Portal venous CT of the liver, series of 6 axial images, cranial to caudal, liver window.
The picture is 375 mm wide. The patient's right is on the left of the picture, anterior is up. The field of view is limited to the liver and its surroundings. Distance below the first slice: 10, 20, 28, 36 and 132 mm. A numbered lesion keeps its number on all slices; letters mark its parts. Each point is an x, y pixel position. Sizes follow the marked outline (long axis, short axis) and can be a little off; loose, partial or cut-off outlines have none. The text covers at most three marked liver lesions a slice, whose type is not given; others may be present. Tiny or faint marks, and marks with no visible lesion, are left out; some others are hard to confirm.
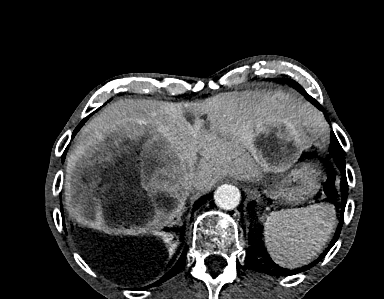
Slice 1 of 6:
At least three marked liver lesions are seen on this slice. (1) Hypoattenuating mass, 11.6 x 10.6 cm, mainly in the right lobe, at (131, 180). (2) Poorly enhancing, hypoattenuating lesion, 4.6 x 3.7 cm, in the left hepatic lobe, at (274, 143). (3) Hypoattenuating lesion, in the left lobe, at (194, 116). Lesion 1 measures about 55 HU against about 95 HU in the liver around it. It is partially enhancing, ranging from about 20 to 90 HU.
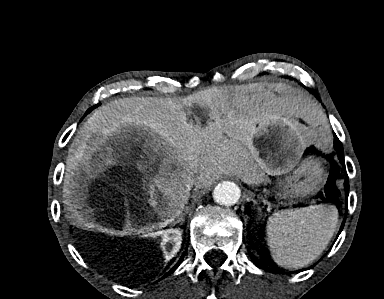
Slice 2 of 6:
Three focal liver lesions are marked on this slice. (1) 11.6 x 10.4 cm round hypoattenuating lesion mainly in the right lobe, at (131, 180). (2) Rounded hypoattenuating, poorly enhancing lesion, 4.8 x 4.8 cm, in the left hepatic lobe, at (278, 146). (3) Hypoattenuating lesion, 2.8 x 2.3 cm, in the left lobe, at (197, 115). Lesion 1 measures about 55 HU against about 100 HU in the liver around it. It is partially enhancing, ranging from about 15 to 90 HU.
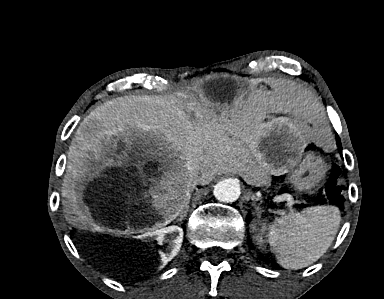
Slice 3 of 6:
This slice shows at least four marked liver lesions. (1) Rounded hypoattenuating lesion, 11.7 x 10.0 cm, mostly in the right hepatic lobe, at (134, 180). (2) 4.6 x 4.3 cm rounded hypoattenuating mass in the left hepatic lobe, at (280, 147). (4) Hypoattenuating, poorly enhancing lesion, in the left liver lobe, at (217, 89). It is larger on the slices below. Lesion 1's attenuation is about 55 HU; the adjacent liver is about 100 HU. It is partially enhancing, ranging from about 15 to 90 HU.
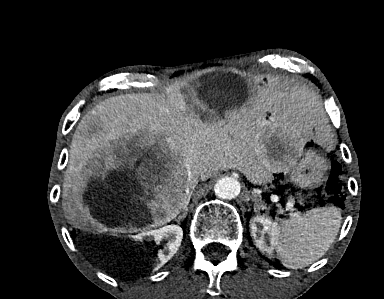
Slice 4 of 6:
This slice shows four marked areas, which belong to three liver lesions. (1a) 11.5 x 9.3 cm hypoattenuating part mostly in the right hepatic lobe, at (129, 183). (4) Large poorly enhancing, hypoattenuating mass lesion in the left lobe, at (217, 90). This slice passes near its upper end. (2) Rounded hypoattenuating mass lesion, 4.0 x 3.4 cm, in the left lobe, at (280, 147). Part 1a measures about 55 HU against about 100 HU in the liver around it. It enhances only in part, measuring from about 20 to 90 HU.
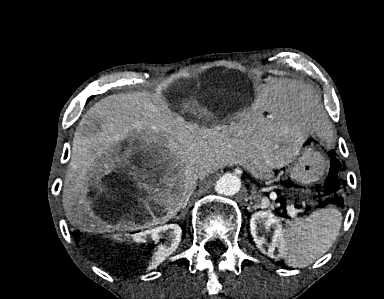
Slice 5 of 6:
This slice shows four marked areas, which belong to three liver lesions. (1a) 10.3 x 8.8 cm hypoattenuating part mainly in the right lobe, at (138, 178). (4) Hypoattenuating, poorly enhancing lesion, 9.0 x 6.2 cm, in the left lobe, at (207, 95). (1b) 2.3 x 1.8 cm slightly hypoattenuating part in the right lobe, at (92, 125). Part 1a is hypoattenuating to the liver parenchyma by about 40 HU (60 versus 100 HU). It enhances only in part, measuring from about 25 to 85 HU.
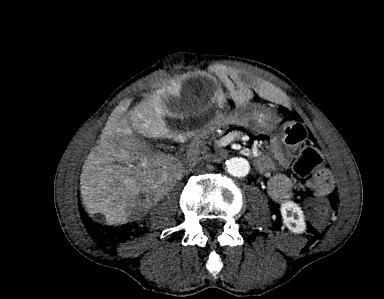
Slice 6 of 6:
This slice shows four marked liver lesions. (4) Large hypoattenuating mass lesion mainly in the left lobe, at (190, 102). This slice passes near its lower end. (5) Hypoattenuating lesion, in the right liver lobe, at (139, 205). (6) Rounded hypoattenuating focal lesion, 1.3 x 1.1 cm, in the right hepatic lobe, at (99, 218). Lesion 4's attenuation is about 50 HU; the adjacent liver is about 80 HU. It enhances only in part, measuring from about 35 to 100 HU.
IMPRESSION: Seven marked liver lesions are seen on these slices in both lobes. The largest spans 114 mm transverse, 118 mm anteroposterior and 108 mm craniocaudal, volume about 680 mL.